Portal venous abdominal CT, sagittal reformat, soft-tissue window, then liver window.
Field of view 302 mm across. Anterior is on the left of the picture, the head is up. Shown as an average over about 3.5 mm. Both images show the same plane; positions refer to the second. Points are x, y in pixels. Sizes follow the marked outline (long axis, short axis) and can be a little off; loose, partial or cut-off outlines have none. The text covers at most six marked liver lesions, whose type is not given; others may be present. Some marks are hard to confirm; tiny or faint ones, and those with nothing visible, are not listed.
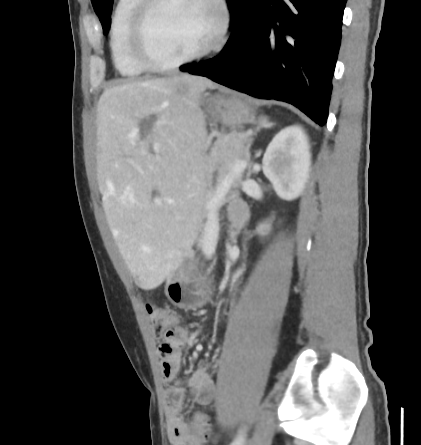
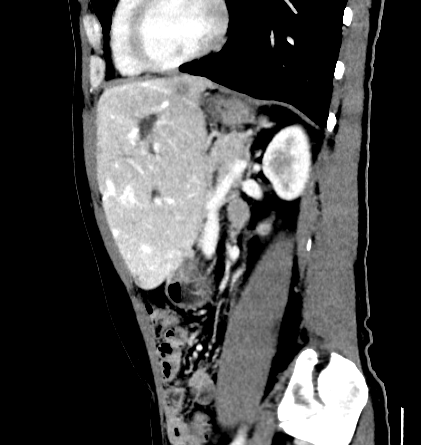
On this image: This plane shows two marked liver lesions. (1) Hypoattenuating focal lesion, in the left liver lobe, at (146, 125). (2) Hypoattenuating focal lesion, 10 x 9 mm, in the left hepatic lobe, at (182, 88). Lesion 1 measures about 40 HU against about 115 HU in the liver around it. It is well circumscribed.
Conclusion: Multiple liver lesions in the left lobe.